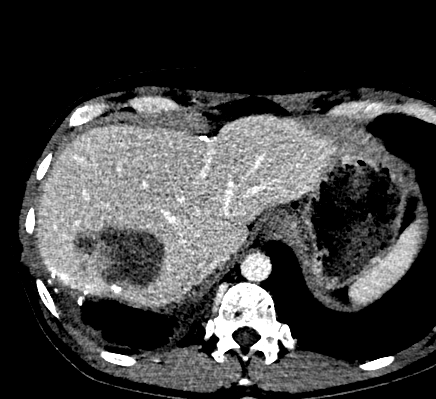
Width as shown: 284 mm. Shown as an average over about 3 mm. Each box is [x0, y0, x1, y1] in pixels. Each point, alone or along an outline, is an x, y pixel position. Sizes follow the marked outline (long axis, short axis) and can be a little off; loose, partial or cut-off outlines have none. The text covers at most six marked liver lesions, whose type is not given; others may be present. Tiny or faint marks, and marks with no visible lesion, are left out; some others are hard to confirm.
Liver CT, portal venous phase, axial slice, liver window, W 160 L 90.
{"findings": "Ovoid hypoattenuating mass lesion in the right lobe, posteriorly, about 6.0 x 4.0 cm.", "appearance": "Its attenuation is about 50 HU; the adjacent liver is about 115 HU. It enhances only in part, measuring from about 30 to 90 HU.", "position": "[75, 226, 164, 287].", "impression": "Ovoid hypoattenuating mass lesion in the right lobe, 6.0 cm on this slice."}